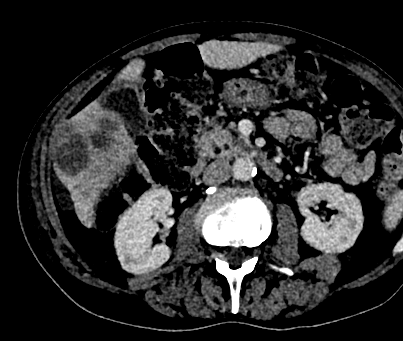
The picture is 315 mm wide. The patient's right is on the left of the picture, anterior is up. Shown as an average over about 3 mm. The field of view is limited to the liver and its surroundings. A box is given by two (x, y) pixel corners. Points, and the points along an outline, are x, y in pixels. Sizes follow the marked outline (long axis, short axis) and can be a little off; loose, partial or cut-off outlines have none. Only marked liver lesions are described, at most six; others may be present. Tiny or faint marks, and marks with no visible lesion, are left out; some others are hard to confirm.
CT abdomen with intravenous contrast, portal venous phase, axial image, liver window, W 150 L 80.
This slice shows a large lobulated hypoattenuating, poorly enhancing mass lesion in the right liver lobe. This slice passes near its lower end. Its attenuation is about 45 HU; the adjacent liver is about 75 HU. It could be a cluster of lesions or two adjacent lesions that have merged. It lies at (70, 151).